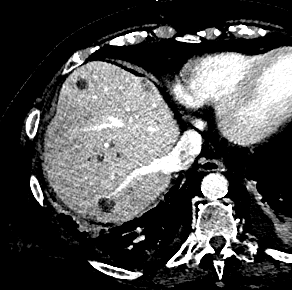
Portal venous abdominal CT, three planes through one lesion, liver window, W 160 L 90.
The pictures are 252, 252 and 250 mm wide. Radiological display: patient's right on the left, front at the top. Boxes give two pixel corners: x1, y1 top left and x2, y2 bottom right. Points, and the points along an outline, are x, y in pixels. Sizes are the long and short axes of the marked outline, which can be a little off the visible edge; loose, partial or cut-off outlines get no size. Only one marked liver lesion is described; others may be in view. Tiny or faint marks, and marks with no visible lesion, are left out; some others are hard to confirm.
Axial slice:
There is a rounded hypoattenuating lesion in the right lobe, toward the back, measuring about 15 by 13 mm. Its attenuation is about 40 HU; the adjacent liver is about 105 HU. It is well circumscribed. Location on the image: x1=98 y1=198 x2=114 y2=212.
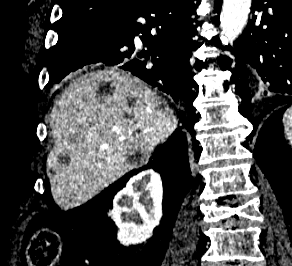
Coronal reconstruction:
It lies at (105, 89).
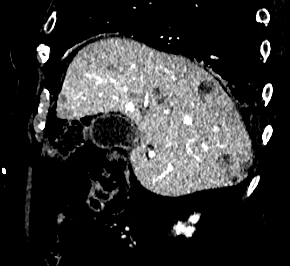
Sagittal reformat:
18 by 12 mm. Location on the image: x1=198 y1=81 x2=213 y2=100.
Conclusion: Rounded hypoattenuating lesion in the right lobe.